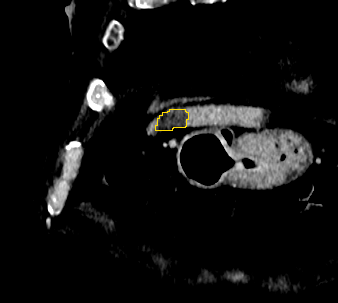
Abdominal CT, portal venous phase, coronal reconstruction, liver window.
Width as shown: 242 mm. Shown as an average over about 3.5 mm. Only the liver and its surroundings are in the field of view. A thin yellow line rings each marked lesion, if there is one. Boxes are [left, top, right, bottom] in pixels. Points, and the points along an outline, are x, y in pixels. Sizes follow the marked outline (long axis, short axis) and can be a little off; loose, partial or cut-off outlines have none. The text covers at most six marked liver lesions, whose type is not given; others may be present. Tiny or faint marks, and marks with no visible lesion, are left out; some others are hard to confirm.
This plane shows an oval lesion in the liver, about 2.5 x 1.4 cm.